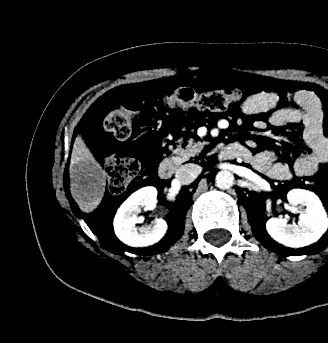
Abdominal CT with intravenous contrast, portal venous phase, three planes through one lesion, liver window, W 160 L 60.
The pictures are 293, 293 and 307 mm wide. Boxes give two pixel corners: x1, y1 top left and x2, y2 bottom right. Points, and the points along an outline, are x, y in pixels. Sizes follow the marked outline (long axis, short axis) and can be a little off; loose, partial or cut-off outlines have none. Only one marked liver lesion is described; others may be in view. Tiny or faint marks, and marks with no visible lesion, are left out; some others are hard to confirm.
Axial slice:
A lesion is seen in the right liver lobe; it measures about 39 by 30 mm on this slice. Location on the image: x1=71 y1=160 x2=104 y2=202.
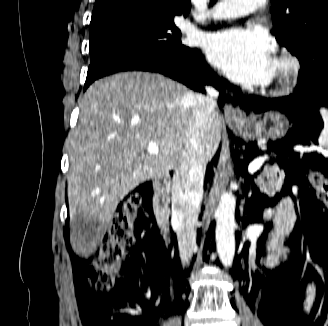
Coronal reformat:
34 by 32 mm. Its bounding box is x1=70 y1=212 x2=104 y2=245.
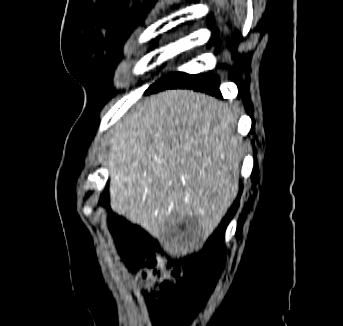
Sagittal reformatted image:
39 by 31 mm. Its bounding box is x1=160 y1=210 x2=202 y2=245.
IMPRESSION: The lesion is 3.1 x 3.8 x 3.2 cm in extent (transverse x anteroposterior x craniocaudal), about 20 mL.